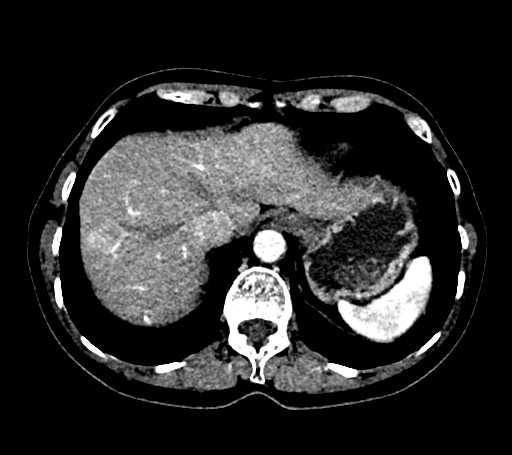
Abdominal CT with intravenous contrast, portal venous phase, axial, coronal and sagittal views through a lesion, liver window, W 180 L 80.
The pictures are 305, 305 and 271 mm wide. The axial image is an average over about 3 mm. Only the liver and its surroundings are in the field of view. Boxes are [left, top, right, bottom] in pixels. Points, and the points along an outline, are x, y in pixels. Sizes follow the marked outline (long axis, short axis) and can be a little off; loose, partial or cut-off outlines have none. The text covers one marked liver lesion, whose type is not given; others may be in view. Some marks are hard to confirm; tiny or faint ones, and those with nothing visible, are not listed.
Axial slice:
This slice shows a hyperattenuating lesion in the right lobe. It measures about 110 HU against about 90 HU in the liver around it. It lies at (106, 239).
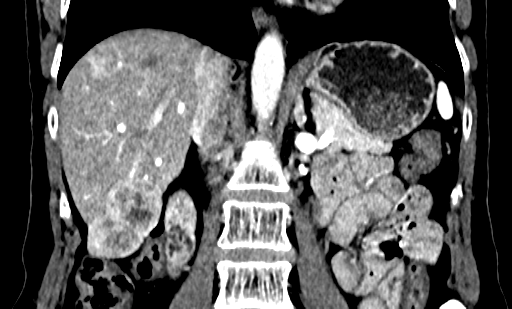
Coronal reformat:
Location on the image: (102, 60).
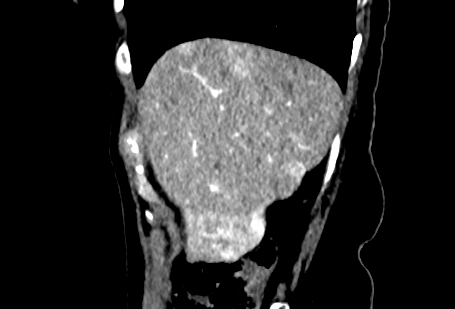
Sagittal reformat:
Position: (240, 62).
IMPRESSION: Hyperattenuating lesion in the right lobe.